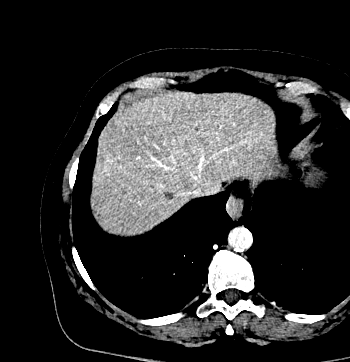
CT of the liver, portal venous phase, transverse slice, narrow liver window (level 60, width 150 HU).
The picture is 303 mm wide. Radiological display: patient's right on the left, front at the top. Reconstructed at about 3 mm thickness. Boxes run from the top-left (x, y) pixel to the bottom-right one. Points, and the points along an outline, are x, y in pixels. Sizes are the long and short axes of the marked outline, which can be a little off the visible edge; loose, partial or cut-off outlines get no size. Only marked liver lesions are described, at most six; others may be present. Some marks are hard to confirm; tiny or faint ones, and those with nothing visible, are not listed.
{"findings": "This slice shows a hypoattenuating focal lesion in the liver, about 0.5 cm. At this size it is too small to characterize.", "position": "(166, 194) to (171, 197).", "impression": "Hypoattenuating focal lesion in the liver, up to 5 mm here."}